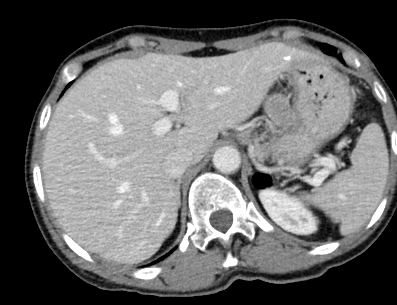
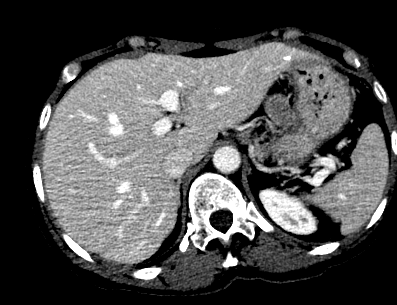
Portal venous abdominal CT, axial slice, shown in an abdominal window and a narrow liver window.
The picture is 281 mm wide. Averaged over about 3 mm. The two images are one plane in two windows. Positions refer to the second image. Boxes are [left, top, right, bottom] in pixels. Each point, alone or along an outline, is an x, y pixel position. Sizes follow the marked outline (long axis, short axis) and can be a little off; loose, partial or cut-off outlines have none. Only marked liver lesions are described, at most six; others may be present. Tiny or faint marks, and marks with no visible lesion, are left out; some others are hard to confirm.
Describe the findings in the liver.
There is a markedly hyperattenuating lesion in the left liver lobe, measuring about 0.6 x 0.4 cm. At this size it is too small to characterize.
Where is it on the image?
Location on the image: [283, 56, 291, 61].